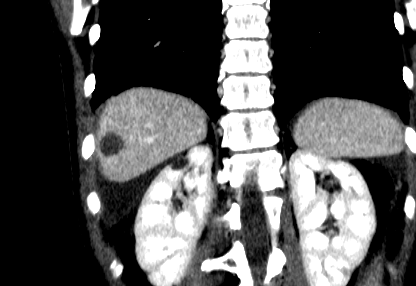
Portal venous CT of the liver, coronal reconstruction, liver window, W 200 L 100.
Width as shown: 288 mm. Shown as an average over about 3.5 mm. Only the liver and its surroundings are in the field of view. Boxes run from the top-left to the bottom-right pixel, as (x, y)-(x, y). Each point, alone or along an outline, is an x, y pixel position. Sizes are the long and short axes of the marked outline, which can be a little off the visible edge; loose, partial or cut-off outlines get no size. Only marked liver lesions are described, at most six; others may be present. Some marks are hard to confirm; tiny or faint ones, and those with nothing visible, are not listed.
On this image: There is a hypoattenuating, poorly enhancing lesion in the right hepatic lobe, measuring about 1.8 x 1.7 cm. It is hypoattenuating to the liver parenchyma by about 80 HU (45 versus 125 HU). Its margin is well defined. Its bounding box is (99, 132)-(123, 155).
IMPRESSION: Hypoattenuating, poorly enhancing lesion in the right hepatic lobe, up to 1.8 cm here.